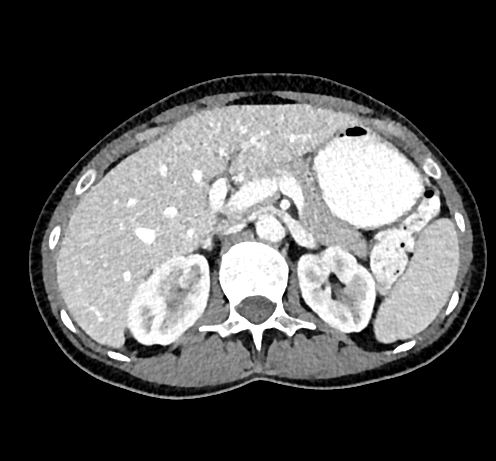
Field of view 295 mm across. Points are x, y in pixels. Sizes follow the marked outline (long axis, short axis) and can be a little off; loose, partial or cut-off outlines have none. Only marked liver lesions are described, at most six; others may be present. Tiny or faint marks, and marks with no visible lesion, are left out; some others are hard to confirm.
CT of the liver, axial slice, soft-tissue window.
No liver lesion is outlined on this slice. The liver measures about 155 HU.